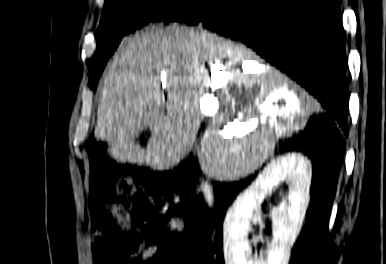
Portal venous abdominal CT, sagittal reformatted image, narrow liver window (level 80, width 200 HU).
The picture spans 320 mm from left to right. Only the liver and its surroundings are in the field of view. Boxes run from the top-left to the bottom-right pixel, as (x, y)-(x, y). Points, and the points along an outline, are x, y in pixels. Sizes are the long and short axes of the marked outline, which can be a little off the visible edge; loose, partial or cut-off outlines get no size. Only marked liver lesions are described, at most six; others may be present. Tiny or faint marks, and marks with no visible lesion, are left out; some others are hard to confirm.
Description: There is a large lobulated heterogeneous lesion in the right lobe, abutting the liver capsule. It could be a cluster of lesions or two adjacent lesions that have merged. It contains markedly hyperattenuating material (over 1000 HU) at (246, 127). Position: (243, 84).
Summary: Large lobulated heterogeneous lesion in the right lobe.